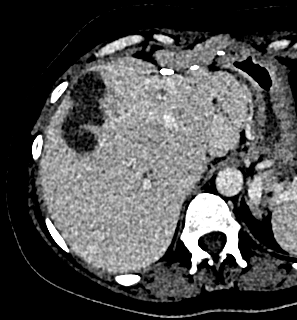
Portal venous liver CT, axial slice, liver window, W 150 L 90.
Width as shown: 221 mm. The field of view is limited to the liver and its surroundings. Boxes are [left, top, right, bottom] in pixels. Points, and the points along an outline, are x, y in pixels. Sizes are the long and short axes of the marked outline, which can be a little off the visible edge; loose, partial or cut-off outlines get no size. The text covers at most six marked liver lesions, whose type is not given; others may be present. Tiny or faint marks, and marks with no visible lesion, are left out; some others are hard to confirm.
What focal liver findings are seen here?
There is a hypoattenuating lesion in the right hepatic lobe, measuring about 62 by 29 mm.
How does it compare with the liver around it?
It is hypoattenuating to the liver parenchyma by about 70 HU (35 versus 105 HU). It enhances only in part, measuring from about 20 to 75 HU. It is well defined.
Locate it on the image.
Its bounding box is [61, 71, 109, 153].